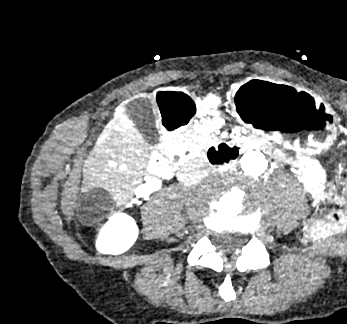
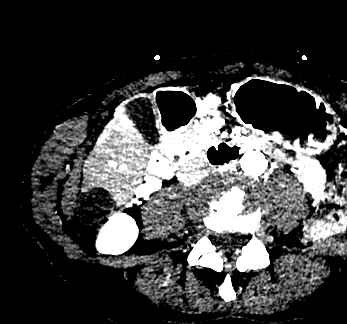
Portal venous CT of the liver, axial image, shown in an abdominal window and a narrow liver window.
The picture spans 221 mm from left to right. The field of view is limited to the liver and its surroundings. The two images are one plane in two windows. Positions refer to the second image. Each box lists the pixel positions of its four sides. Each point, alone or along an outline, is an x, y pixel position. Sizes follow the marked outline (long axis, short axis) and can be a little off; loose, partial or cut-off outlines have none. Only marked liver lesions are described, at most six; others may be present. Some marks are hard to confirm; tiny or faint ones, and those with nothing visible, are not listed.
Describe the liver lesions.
Hypoattenuating focal lesion in the right lobe, subcapsular, about 26 by 22 mm.
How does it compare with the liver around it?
It measures about 15 HU against about 170 HU in the liver around it. It is heterogeneous, ranging from about -20 to 55 HU.
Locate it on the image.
Its edge follows (90, 189) (103, 189) (111, 198) (111, 210) (98, 222) (94, 224) (83, 224) (77, 219) (77, 200) (82, 194).